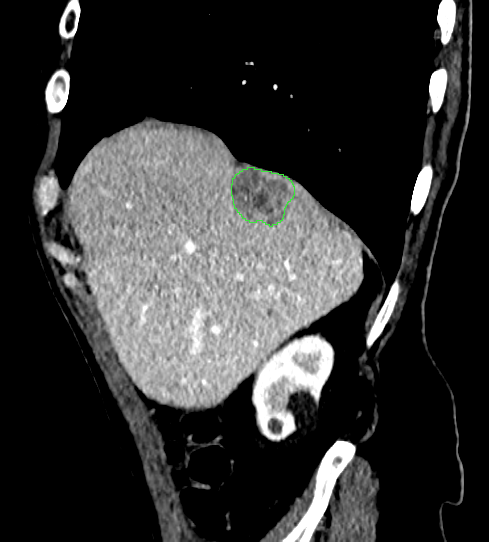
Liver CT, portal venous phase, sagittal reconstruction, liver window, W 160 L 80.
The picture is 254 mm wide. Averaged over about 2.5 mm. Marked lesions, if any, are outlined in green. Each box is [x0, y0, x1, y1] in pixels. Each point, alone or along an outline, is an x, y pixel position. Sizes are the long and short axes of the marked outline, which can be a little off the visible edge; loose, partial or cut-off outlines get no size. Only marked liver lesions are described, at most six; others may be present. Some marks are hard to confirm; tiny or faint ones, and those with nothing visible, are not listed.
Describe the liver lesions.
Hypoattenuating mass lesion in the right hepatic lobe, subcapsular, about 33 by 30 mm.
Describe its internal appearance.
It measures about 70 HU against about 100 HU in the liver around it.